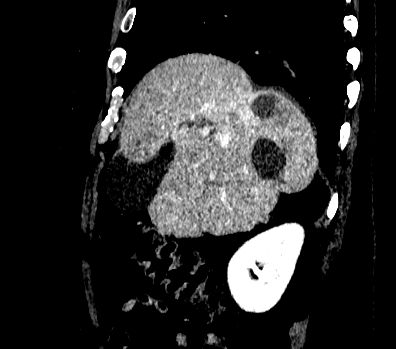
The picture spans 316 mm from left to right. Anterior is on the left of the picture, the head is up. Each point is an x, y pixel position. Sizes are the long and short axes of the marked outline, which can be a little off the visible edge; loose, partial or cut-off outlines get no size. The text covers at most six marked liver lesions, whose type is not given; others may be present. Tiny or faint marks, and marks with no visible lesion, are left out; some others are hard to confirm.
Portal venous liver CT, sagittal reformatted image, liver window.
- Findings: At least two marked liver lesions are seen on this plane. (1) 36 x 28 mm hypoattenuating mass lesion in the right hepatic lobe, toward the back, at (268, 160). (2) Hypoattenuating, poorly enhancing lesion in the right hepatic lobe, posteriorly, at (266, 106).
- Appearance: Lesion 1 is hypoattenuating to the liver parenchyma by about 80 HU (30 versus 110 HU). It is well circumscribed.
- Impression: Multiple liver lesions in the right lobe.